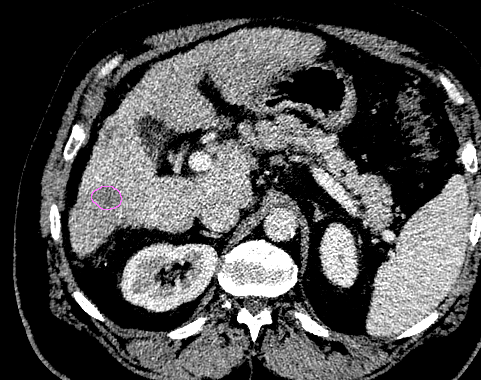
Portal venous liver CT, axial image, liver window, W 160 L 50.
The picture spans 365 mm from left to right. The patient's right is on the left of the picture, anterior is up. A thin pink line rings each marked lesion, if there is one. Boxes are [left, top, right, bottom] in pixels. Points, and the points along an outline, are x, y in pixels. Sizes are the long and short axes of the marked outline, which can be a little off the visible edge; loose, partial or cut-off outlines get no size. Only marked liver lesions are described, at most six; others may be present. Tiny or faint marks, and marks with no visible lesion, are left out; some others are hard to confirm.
Description: This slice shows an ovoid hypoattenuating focal lesion in the right lobe, about 22 by 17 mm. It is hypoattenuating to the liver parenchyma by about 25 HU (50 versus 75 HU).
IMPRESSION: Ovoid hypoattenuating focal lesion in the right lobe, up to 2.2 cm here.